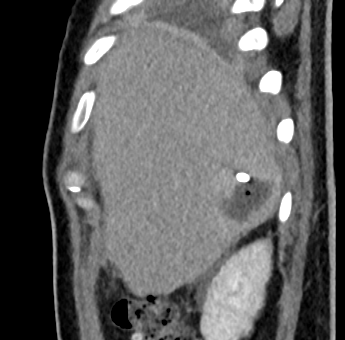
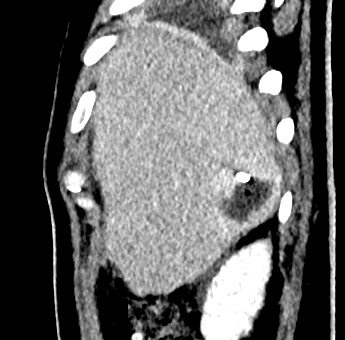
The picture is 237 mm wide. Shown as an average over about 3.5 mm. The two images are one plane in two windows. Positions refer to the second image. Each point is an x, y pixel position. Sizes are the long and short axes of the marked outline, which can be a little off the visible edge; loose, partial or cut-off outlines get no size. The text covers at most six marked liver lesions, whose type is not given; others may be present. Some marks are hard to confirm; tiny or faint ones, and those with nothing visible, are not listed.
Liver CT, sagittal reformatted image, shown in an abdominal window and a narrow liver window.
There is an oval hypoattenuating focal lesion in the right liver lobe, toward the back, measuring about 38 x 22 mm. It measures about 15 HU against about 85 HU in the liver around it.